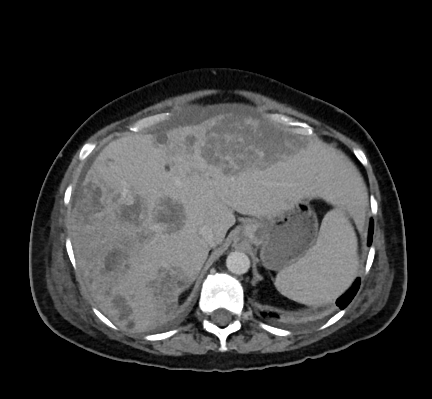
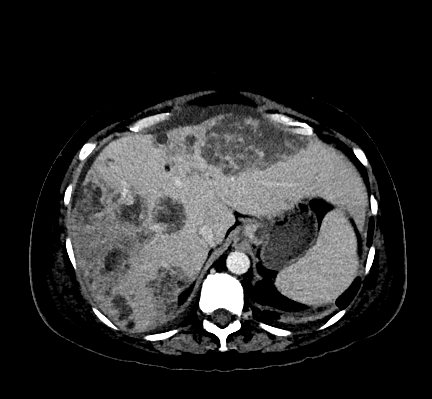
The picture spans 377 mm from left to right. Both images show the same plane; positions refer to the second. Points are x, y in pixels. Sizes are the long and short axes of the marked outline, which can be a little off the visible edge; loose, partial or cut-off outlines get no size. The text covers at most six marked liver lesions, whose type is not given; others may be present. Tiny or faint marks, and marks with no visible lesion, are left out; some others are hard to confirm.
Abdominal CT, portal venous phase, axial image, soft-tissue window, then liver window.
Description: There are five marked areas on this slice; they are parts of three liver lesions. (1a) Large poorly enhancing, hypoattenuating part, mostly in the right hepatic lobe, at (93, 205). (1b) Large hypoattenuating, poorly enhancing part in the left liver lobe, at (236, 140). (2) 44 x 34 mm hypoattenuating, poorly enhancing mass mostly in the right hepatic lobe, subcapsular, at (170, 282). (1c) Hypoattenuating part, 33 x 16 mm, in the right liver lobe, toward the back, at (122, 310). (3) Hypoattenuating lesion, 6 mm, in the liver, at (167, 167). Lesion 3 is too small to characterize. Part 1a measures about 50 HU against about 80 HU in the liver around it. It could be a cluster of lesions or two adjacent lesions that have merged.
Impression: Multiple liver lesions in both lobes. All are hypoattenuating to the liver.